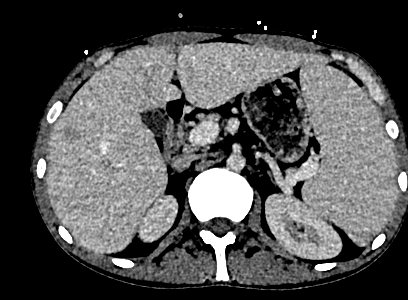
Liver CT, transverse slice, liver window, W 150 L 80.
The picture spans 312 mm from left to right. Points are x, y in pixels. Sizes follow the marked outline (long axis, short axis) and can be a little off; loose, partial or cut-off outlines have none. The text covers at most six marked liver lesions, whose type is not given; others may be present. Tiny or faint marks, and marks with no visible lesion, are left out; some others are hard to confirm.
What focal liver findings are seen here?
An oval hypoattenuating focal lesion is seen in the right hepatic lobe; it measures about 1.4 x 1.0 cm on this slice.
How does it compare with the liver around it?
It measures about 75 HU against about 95 HU in the liver around it.
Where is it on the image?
Position: (68, 132).